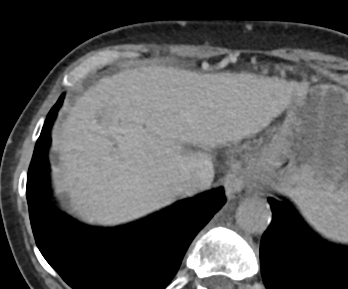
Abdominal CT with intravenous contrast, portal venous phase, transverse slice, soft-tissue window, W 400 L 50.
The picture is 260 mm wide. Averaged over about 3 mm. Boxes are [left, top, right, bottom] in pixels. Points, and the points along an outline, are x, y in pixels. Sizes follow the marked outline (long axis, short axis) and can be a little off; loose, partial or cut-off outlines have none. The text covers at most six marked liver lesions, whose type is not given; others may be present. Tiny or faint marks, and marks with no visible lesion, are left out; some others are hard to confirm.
This slice shows two marked liver lesions. (1) 1.5 x 1.3 cm rounded hypoattenuating lesion in the right hepatic lobe, within [96, 106, 112, 124]. (2) Oval hypoattenuating lesion, 1.1 x 0.7 cm, in the right lobe, toward the back, subcapsular, within [60, 192, 69, 205]. Lesion 1's attenuation is about 75 HU; the adjacent liver is about 95 HU.